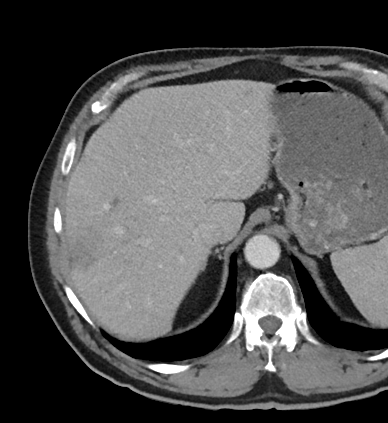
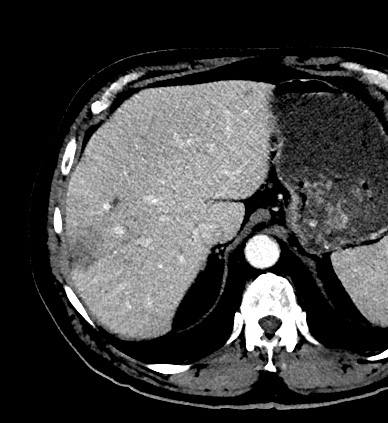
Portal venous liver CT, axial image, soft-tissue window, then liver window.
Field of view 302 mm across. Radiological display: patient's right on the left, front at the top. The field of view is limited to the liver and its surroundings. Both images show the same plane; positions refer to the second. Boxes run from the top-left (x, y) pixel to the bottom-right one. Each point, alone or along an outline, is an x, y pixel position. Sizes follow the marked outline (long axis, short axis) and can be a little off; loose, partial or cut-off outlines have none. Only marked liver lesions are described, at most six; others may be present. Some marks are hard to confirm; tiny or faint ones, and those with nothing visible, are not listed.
Description: Three marked liver lesions are seen on this slice. (1) Hypoattenuating lesion in the right liver lobe, at (82, 251). (2) Hypoattenuating lesion, 7 by 5 mm, in the left hepatic lobe, within (244, 89) to (251, 95). (3) Hypoattenuating focal lesion, 6 mm, in the right lobe, outline 115,198 118,199 118,202 116,204 113,204 112,202. At this size, lesions 2 and 3 are too small to characterize. Lesion 1's attenuation is about 65 HU; the adjacent liver is about 90 HU.
Impression: Multiple liver lesions in both lobes. All are hypoattenuating to the liver.